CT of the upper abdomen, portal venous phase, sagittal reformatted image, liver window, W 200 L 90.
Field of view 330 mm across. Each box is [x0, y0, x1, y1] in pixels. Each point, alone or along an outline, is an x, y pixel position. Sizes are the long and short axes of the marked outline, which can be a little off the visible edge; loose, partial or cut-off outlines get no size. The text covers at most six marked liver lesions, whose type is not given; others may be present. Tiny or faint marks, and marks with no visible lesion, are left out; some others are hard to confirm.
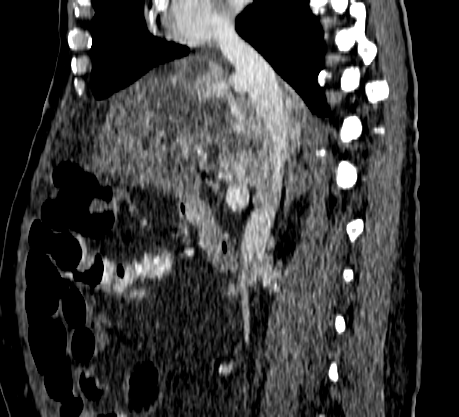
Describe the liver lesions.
Large hypoattenuating lesion mostly in the left hepatic lobe, abutting the liver capsule.
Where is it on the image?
Location on the image: (195, 126).